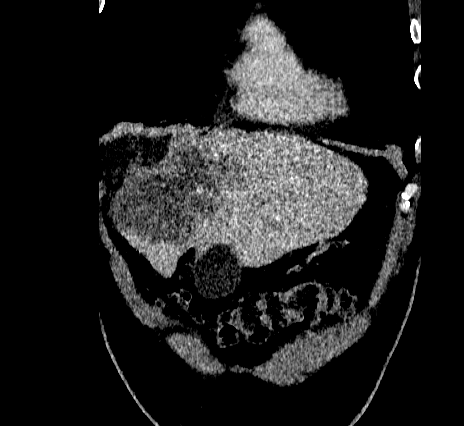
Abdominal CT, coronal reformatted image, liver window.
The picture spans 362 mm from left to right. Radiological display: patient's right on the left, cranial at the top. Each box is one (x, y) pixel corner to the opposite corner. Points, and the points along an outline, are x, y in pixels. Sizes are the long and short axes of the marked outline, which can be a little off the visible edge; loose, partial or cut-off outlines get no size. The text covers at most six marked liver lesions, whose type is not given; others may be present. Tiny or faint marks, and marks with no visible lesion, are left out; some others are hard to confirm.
A large lobulated hypoattenuating mass is seen in the liver. It is hypoattenuating to the liver parenchyma by about 35 HU (40 versus 75 HU). It may consist of adjoining lesions. It lies at (161, 207).